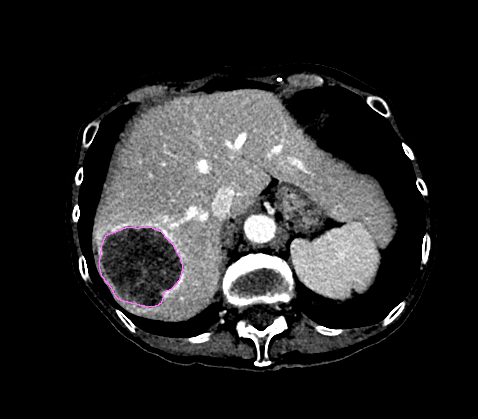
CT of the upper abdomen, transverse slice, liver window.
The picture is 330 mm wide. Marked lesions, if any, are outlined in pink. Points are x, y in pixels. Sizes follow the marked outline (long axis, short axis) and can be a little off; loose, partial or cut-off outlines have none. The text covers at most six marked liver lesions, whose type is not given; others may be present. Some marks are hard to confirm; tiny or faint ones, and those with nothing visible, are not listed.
A round hypoattenuating lesion is seen in the right liver lobe, toward the back, subcapsular; it measures about 59 x 52 mm on this slice. It is hypoattenuating to the liver parenchyma by about 90 HU (50 versus 140 HU). It is well defined.